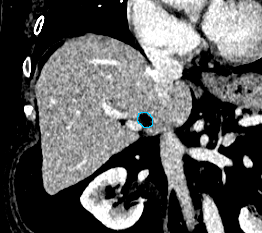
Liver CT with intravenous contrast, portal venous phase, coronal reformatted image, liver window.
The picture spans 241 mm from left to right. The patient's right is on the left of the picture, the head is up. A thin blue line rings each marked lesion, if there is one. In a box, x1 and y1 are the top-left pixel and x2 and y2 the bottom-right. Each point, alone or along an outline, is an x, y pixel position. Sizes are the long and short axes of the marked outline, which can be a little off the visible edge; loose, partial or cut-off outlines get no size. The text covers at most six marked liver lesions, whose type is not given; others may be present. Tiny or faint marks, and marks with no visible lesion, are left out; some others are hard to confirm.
{"findings": "Ovoid hypoattenuating lesion in the right hepatic lobe, about 1.5 x 1.1 cm.", "appearance": "It is well defined.", "impression": "Ovoid hypoattenuating lesion, 1.5 cm, in the right hepatic lobe."}